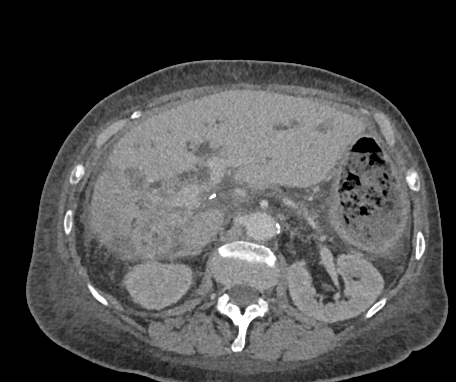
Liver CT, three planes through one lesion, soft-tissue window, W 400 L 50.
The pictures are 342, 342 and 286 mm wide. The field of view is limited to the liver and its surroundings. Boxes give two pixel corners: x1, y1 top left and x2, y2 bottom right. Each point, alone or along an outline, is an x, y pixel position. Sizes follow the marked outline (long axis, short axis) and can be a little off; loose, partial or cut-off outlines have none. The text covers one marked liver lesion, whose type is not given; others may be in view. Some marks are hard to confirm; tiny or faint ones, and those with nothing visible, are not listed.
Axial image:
A hypoattenuating focal lesion is seen in the left liver lobe; it measures about 1.3 x 0.9 cm on this slice. Its attenuation is about 50 HU; the adjacent liver is about 85 HU. Outline: 324,120 330,120 331,128 325,132 320,132 316,129 316,127.
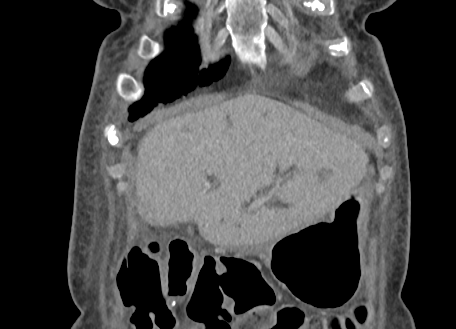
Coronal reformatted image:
1.2 x 1.2 cm. Its edge follows 320,168 326,168 331,171 330,178 325,182 321,182 318,178 317,171.
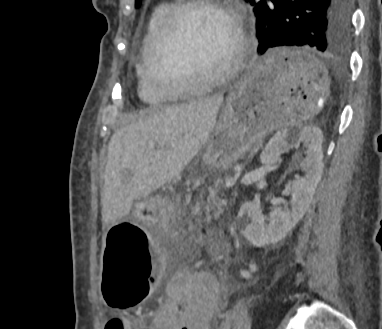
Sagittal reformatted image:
1.2 x 1.0 cm. Outline: 124,168 129,168 132,172 131,178 127,182 123,182 120,176 120,172.
Impression: The lesion has a longest axial diameter of 13 mm over all slices, spans 11 mm from top to bottom and holds about 0.64 mL.